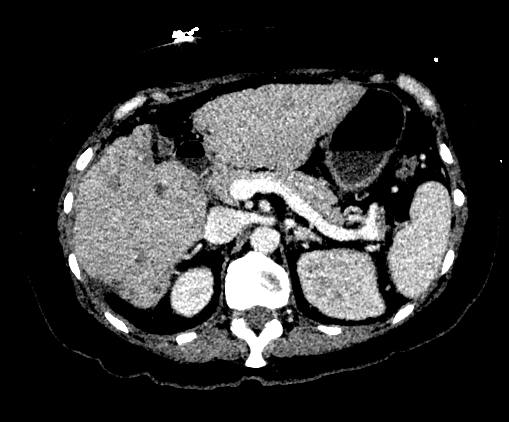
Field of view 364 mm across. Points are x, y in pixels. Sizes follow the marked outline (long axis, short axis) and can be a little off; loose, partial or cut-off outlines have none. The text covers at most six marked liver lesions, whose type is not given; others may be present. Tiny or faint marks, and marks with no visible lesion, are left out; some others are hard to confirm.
Portal venous liver CT, transverse slice, liver window.
On this image: At least three marked liver lesions are seen on this slice. (1) 9 mm hypoattenuating lesion in the right lobe, at (159, 189). (2) 9 by 7 mm hypoattenuating lesion in the right hepatic lobe, at (141, 259). (3) Hypoattenuating lesion in the liver, at (212, 153).
IMPRESSION: Multiple liver lesions. All are hypoattenuating to the liver.